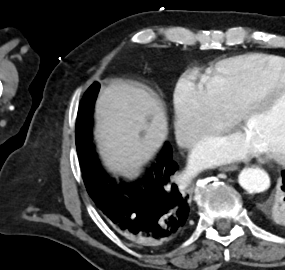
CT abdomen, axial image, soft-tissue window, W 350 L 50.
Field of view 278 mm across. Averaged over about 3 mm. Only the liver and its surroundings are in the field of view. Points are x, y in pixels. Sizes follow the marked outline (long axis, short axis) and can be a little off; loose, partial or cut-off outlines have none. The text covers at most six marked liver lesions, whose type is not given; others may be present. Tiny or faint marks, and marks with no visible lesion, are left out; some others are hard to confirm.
- Findings: Two focal liver lesions are marked on this slice. (1) 0.8 cm hypoattenuating lesion in the right hepatic lobe, at (142, 133). (2) Hypoattenuating lesion, in the right lobe, at (149, 119). This slice passes near its lower end. At this size, lesion 1 is too small to characterize.
- Impression: Multiple liver lesions in the right lobe, up to 8 mm here.